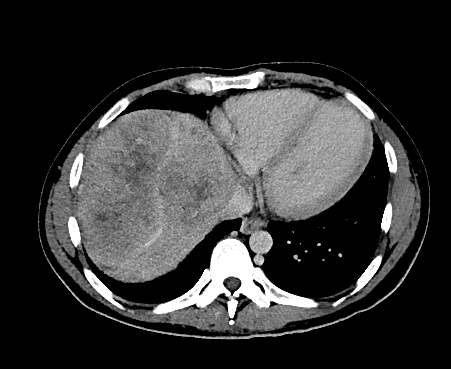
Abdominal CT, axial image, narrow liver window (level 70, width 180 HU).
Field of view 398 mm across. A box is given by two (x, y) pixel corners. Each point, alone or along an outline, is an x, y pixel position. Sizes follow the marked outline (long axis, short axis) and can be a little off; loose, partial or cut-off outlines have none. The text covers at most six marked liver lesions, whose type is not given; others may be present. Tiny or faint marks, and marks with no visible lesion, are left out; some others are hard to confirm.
There is a faintly hypoattenuating mass lesion in the liver, measuring about 14.6 x 12.6 cm overall. It measures about 65 HU against about 80 HU in the liver around it. Its outline is notched, as when neighboring lesions touch. Its bounding box is (78, 111)-(236, 260).